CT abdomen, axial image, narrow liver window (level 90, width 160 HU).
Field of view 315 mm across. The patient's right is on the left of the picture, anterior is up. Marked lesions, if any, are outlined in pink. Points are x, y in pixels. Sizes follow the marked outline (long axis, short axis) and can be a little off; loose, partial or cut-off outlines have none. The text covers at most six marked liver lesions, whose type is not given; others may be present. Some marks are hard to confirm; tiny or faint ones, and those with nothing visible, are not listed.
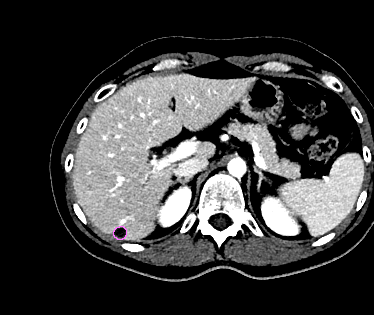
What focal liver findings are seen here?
A round hypoattenuating lesion is seen in the right hepatic lobe, toward the back; it measures about 10 by 10 mm on this slice.
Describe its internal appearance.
It measures about 10 HU against about 120 HU in the liver around it. Its margin is well defined.